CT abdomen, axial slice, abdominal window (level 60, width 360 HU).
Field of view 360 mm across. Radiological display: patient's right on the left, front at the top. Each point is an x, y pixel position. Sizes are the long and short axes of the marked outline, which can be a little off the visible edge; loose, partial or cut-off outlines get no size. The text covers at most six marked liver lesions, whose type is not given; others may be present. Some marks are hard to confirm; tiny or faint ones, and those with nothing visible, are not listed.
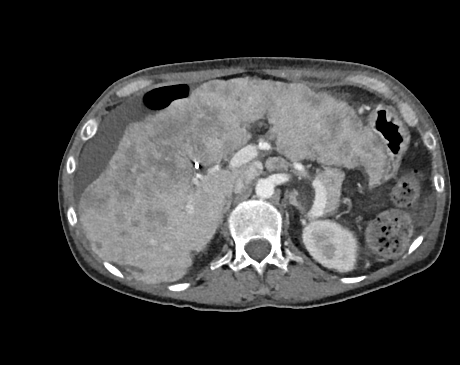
At least five marked liver lesions are seen on this slice. (1) Large lobulated hypoattenuating mass mostly in the right hepatic lobe, at (157, 156). (2) Hypoattenuating mass lesion, mostly in the left hepatic lobe, at (335, 122). This slice passes near its lower end. (3) 1.8 x 1.7 cm round hypoattenuating lesion in the left lobe, at (312, 95). (4) 1.8 x 1.0 cm hypoattenuating lesion in the left lobe, at (227, 88). (5) 0.4 cm hypoattenuating focal lesion in the right hepatic lobe, posteriorly, at (98, 245). At this size, lesion 5 is too small to characterize. Lesion 1's attenuation is about 80 HU; the adjacent liver is about 105 HU. It could be a cluster of lesions or two adjacent lesions that have merged.